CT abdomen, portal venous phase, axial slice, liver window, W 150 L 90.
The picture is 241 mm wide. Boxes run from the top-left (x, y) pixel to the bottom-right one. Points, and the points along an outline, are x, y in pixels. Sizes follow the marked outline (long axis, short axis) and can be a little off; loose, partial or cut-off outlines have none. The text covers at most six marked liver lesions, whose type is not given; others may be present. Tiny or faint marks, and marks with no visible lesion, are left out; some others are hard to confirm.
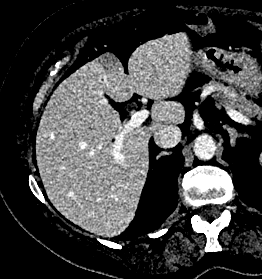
Findings: Rounded hypoattenuating lesion in the right lobe, anteriorly, abutting the liver capsule, about 15 by 15 mm. Its attenuation is about 80 HU; the adjacent liver is about 110 HU. Its bounding box is (100, 54) to (116, 69).
IMPRESSION: Rounded hypoattenuating lesion, 1.5 cm, in the right lobe.